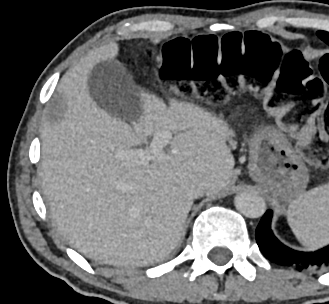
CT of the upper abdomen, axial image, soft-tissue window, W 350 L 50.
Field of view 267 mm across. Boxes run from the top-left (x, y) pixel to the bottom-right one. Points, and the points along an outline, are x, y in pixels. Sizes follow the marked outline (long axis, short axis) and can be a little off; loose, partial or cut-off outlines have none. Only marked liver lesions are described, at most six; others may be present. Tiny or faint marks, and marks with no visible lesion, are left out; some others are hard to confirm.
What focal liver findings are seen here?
This slice shows an ovoid hypoattenuating focal lesion in the right lobe, about 26 x 17 mm.
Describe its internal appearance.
It is hypoattenuating to the liver parenchyma by about 45 HU (45 versus 90 HU).
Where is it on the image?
Location on the image: (45, 94) to (67, 123).